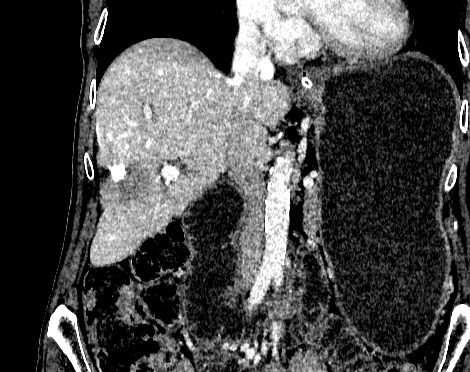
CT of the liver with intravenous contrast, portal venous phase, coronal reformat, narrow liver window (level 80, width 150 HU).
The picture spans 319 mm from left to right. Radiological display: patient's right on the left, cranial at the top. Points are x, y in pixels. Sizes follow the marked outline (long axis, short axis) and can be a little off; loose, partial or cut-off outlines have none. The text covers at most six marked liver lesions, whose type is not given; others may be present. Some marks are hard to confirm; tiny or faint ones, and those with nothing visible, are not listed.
Findings: There is a lobulated heterogeneous lesion in the right hepatic lobe. Its outline is notched, as when neighboring lesions touch. It contains markedly hyperattenuating material (over 500 HU). It lies at (133, 188).
Impression: Lobulated heterogeneous lesion in the right hepatic lobe on this plane.